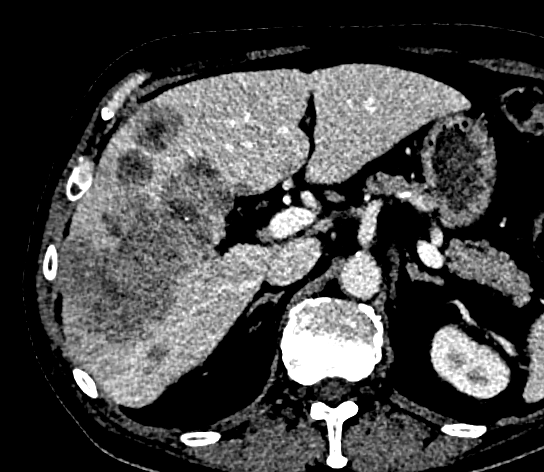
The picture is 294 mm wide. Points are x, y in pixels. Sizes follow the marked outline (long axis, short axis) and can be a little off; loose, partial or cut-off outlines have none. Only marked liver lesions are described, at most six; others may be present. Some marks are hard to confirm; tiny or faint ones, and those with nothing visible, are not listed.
CT abdomen, portal venous phase, axial image, liver window.
This slice shows at least two marked liver lesions. (1) Lobulated hypoattenuating lesion, 13.2 x 6.7 cm overall, mainly in the right lobe, at (121, 278). (2) Rounded hypoattenuating lesion, 1.0 x 0.9 cm, in the right lobe, posteriorly, at (156, 353). Lesion 1's attenuation is about 65 HU; the adjacent liver is about 100 HU. It is partially enhancing, ranging from about 35 to 90 HU. It could be a cluster of lesions or two adjacent lesions that have merged.